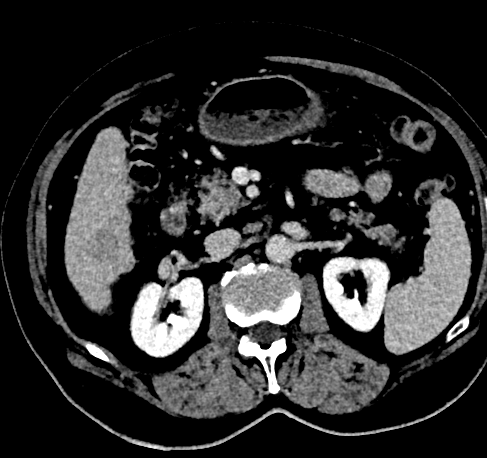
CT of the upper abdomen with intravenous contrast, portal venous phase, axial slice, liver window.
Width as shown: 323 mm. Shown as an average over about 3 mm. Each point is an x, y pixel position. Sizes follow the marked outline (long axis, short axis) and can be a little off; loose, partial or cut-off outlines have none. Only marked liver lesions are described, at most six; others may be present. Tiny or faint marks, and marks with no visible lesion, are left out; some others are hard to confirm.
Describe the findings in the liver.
There is a round mildly hypoattenuating focal lesion in the right liver lobe, measuring about 20 by 19 mm.
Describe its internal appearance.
It is hypoattenuating to the liver parenchyma by about 15 HU (75 versus 90 HU).